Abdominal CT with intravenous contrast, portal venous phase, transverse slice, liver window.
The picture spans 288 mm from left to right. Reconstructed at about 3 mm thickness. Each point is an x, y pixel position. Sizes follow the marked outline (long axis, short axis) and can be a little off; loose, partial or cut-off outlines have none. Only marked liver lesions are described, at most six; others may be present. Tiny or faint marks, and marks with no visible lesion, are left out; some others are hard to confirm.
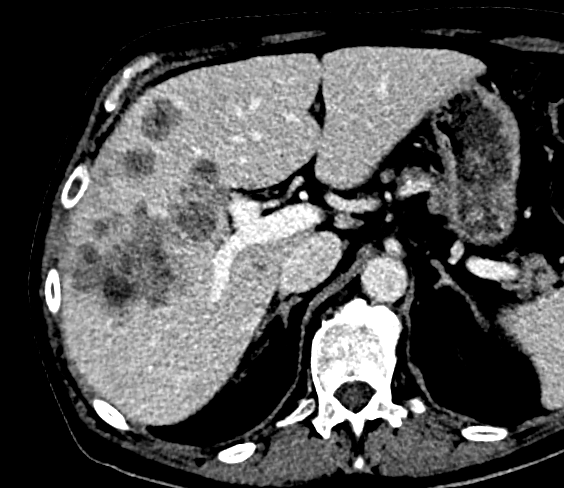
- Findings: There are three marked areas on this slice; they are parts of two liver lesions. (1a) Hypoattenuating part, 96 by 56 mm overall, in the right hepatic lobe, at (127, 263). (2) 22 by 17 mm hypoattenuating lesion in the right hepatic lobe, toward the front, at (162, 116). (1b) Rounded poorly enhancing, hypoattenuating part, 18 by 15 mm, in the right hepatic lobe, toward the front, at (136, 163).
- Appearance: Part 1a is hypoattenuating to the liver parenchyma by about 40 HU (65 versus 105 HU). It enhances only in part, measuring from about 35 to 95 HU. It could be a cluster of lesions or two adjacent lesions that have merged.
- Impression: Multiple liver lesions in the right lobe, up to 9.6 cm here. All are hypoattenuating to the liver.